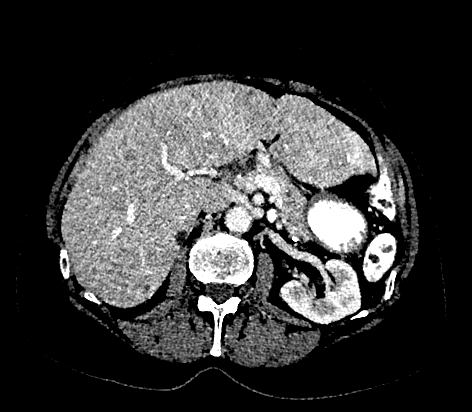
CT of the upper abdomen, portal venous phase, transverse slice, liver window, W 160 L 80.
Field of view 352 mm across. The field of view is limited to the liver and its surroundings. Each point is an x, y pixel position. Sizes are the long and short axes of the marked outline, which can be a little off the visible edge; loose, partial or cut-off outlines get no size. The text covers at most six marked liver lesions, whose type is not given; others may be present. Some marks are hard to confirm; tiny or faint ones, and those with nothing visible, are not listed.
Findings: At least two marked liver lesions are seen on this slice. (1) 1.0 x 0.9 cm rounded hypoattenuating lesion in the liver, subcapsular, at (182, 237). (2) 0.4 cm hypoattenuating focal lesion in the right lobe, toward the back, at (144, 287). Lesion 2 is too small to characterize. Lesion 1 measures about 10 HU against about 100 HU in the liver around it. It is well defined.
IMPRESSION: Multiple liver lesions, up to 1.0 cm here.